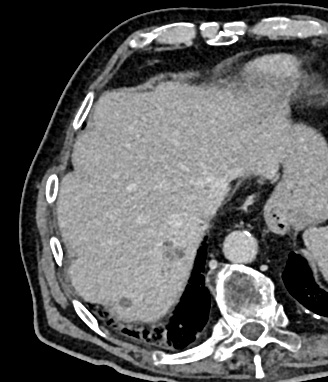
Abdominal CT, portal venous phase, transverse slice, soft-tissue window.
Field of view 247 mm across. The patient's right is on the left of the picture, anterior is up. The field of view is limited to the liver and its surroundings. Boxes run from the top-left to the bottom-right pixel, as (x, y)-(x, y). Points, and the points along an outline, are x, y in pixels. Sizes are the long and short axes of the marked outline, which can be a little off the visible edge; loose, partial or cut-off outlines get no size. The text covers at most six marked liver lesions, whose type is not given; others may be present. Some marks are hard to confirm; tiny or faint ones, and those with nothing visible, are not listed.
Two focal liver lesions are marked on this slice. (1) Ovoid poorly enhancing, hypoattenuating lesion in the right lobe, at (172, 253). This slice passes near its upper end. (2) Hypoattenuating lesion, 10 by 8 mm, in the right lobe, toward the back, outline (122, 298) (130, 299) (131, 304) (127, 307) (121, 306) (119, 304) (119, 300). Lesion 1 is hypoattenuating to the liver parenchyma by about 50 HU (60 versus 110 HU).